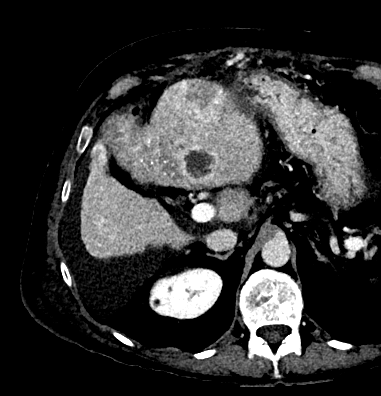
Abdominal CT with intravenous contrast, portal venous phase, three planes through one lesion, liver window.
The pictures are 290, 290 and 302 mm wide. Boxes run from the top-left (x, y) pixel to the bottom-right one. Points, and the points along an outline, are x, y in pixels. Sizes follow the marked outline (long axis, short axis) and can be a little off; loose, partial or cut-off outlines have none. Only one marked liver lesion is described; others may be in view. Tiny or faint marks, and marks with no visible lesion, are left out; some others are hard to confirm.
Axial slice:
There is a hypoattenuating, poorly enhancing focal lesion in the liver, measuring about 22 by 21 mm. It measures about 50 HU against about 120 HU in the liver around it. Its margin is well defined. Position: (185, 151) to (212, 177).
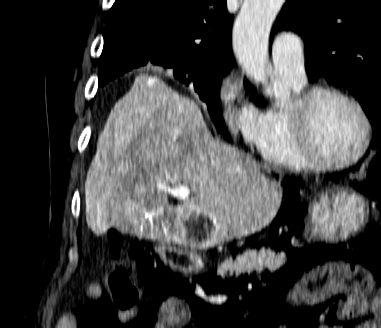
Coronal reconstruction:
25 by 23 mm. Its bounding box is (183, 213) to (212, 243).
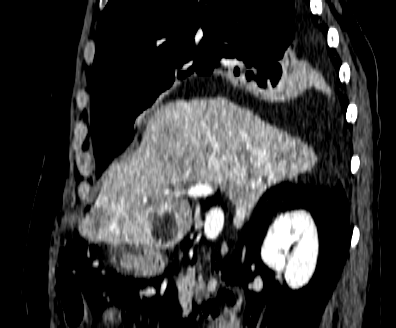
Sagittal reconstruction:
27 by 22 mm. Location on the image: (149, 213) to (177, 243).
IMPRESSION: The lesion is 2.4 x 2.2 x 2.4 cm in extent (transverse x anteroposterior x craniocaudal), about 6.3 mL.